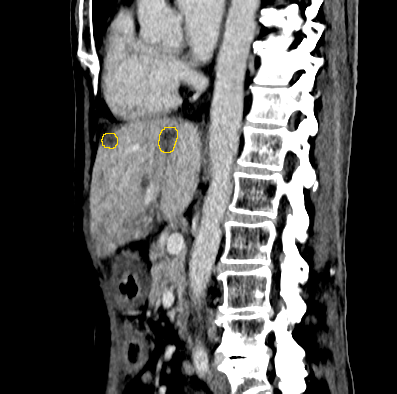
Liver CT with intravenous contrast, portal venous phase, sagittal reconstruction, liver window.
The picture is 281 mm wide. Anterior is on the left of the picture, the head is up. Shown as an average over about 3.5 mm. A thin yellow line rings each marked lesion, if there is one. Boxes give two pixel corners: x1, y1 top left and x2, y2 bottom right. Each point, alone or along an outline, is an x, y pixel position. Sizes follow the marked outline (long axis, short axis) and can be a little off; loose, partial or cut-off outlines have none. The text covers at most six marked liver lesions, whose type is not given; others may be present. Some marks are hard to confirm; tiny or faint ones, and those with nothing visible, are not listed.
FINDINGS: This plane shows two marked liver lesions. (1) 18 x 12 mm oval hypoattenuating, poorly enhancing lesion in the liver, at (168, 136). (2) 11 x 10 mm poorly enhancing, hypoattenuating lesion in the left lobe, at (109, 140). Lesion 1 measures about 50 HU against about 95 HU in the liver around it.
Impression: Multiple liver lesions, up to 1.8 cm here.